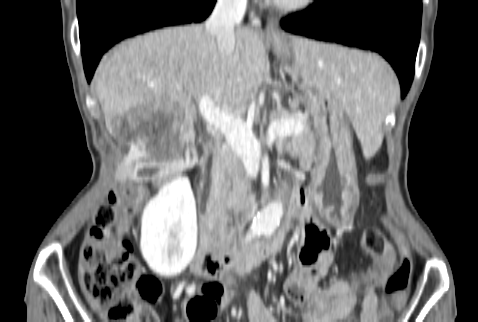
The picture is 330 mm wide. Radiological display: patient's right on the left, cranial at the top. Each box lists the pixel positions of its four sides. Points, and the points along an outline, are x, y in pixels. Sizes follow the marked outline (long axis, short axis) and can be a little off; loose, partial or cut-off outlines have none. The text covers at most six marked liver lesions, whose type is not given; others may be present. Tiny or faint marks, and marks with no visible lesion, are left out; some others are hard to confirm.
CT of the upper abdomen, coronal reconstruction, soft-tissue window.
- Findings: This plane shows a hypoattenuating mass in the right hepatic lobe.
- Appearance: Its attenuation is about 75 HU; the adjacent liver is about 135 HU. It is heterogeneous, ranging from about 30 to 125 HU.
- Position: It lies at (157, 126).
- Impression: Hypoattenuating mass in the right hepatic lobe.